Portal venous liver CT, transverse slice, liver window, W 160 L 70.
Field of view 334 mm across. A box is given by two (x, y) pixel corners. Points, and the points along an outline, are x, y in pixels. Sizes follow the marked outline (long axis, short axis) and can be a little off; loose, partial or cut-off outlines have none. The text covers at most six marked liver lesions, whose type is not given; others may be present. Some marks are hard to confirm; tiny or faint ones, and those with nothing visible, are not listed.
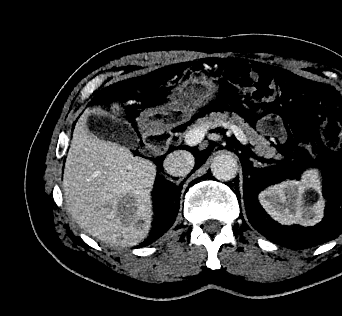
- Findings: At least two marked liver lesions are seen on this slice. (1) Lobulated hypoattenuating lesion, 43 by 30 mm overall, in the right lobe, outline (126, 193) (133, 195) (136, 199) (136, 217) (144, 221) (141, 227) (137, 227) (133, 222) (127, 225) (123, 224) (116, 217) (113, 208) (108, 209) (104, 207) (104, 205) (108, 202) (114, 205) (117, 199) (121, 195). (2) Hypoattenuating lesion in the right lobe, at (116, 110). It is larger on the slices above.
- Appearance: Lesion 1's attenuation is about 65 HU; the adjacent liver is about 90 HU. Its outline is notched, as when neighboring lesions touch.
- Impression: Multiple liver lesions in the right lobe, up to 4.3 cm here.